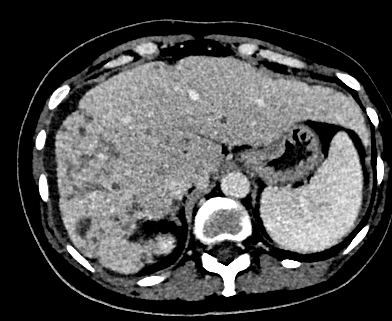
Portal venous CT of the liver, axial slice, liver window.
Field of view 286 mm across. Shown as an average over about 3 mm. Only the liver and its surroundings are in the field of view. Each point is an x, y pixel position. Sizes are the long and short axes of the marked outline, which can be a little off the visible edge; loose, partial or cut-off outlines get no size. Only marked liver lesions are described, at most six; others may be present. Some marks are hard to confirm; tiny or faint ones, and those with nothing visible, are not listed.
There are at least eight marked areas on this slice; they are parts of at least seven liver lesions. (1a) Lobulated faintly hypoattenuating part, in the right lobe, at (75, 169). (2) Hypoattenuating focal lesion, 16 by 12 mm, in the right liver lobe, posteriorly, at (83, 228). (1b) Hypoattenuating part, in the right hepatic lobe, at (108, 149). (3) 9 by 6 mm hypoattenuating focal lesion in the right hepatic lobe, at (136, 208). (4) Hypoattenuating lesion in the right liver lobe, at (87, 118). (5) 5 mm hypoattenuating focal lesion in the right lobe, at (82, 130). At this size, lesion 5 is too small to characterize. Part 1a's attenuation is about 85 HU; the adjacent liver is about 100 HU. It could be a cluster of lesions or two adjacent lesions that have merged.